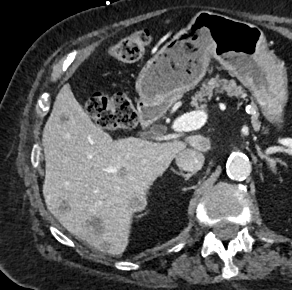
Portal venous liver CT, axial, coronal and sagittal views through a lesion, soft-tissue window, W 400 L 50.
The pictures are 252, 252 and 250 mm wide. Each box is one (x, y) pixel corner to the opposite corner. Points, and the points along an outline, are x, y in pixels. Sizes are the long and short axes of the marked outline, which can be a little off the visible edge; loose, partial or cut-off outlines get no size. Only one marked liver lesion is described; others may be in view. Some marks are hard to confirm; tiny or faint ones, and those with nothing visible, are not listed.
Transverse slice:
This slice shows a hypoattenuating, poorly enhancing focal lesion in the right liver lobe, posteriorly. Its attenuation is about 60 HU; the adjacent liver is about 110 HU. It lies at (94, 227).
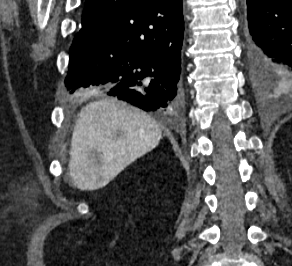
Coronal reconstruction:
Position: (93, 165).
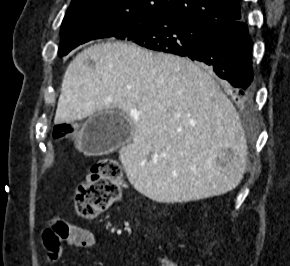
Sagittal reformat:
Location on the image: (227, 159).
Summary: Hypoattenuating, poorly enhancing focal lesion in the right liver lobe.